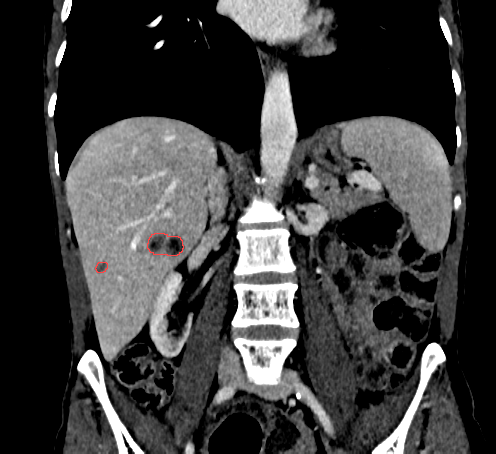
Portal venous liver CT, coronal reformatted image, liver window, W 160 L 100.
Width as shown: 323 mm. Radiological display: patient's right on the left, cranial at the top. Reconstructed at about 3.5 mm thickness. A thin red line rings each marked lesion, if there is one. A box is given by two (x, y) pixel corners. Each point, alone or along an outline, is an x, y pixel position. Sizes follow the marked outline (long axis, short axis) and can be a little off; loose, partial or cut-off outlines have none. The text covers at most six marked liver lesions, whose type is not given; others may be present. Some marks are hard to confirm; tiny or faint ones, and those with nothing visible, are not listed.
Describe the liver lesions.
This plane shows two marked liver lesions. (1) 23 x 13 mm ovoid poorly enhancing, hypoattenuating lesion in the right lobe, at (159, 243). (2) Hypoattenuating focal lesion, 7 mm, in the right hepatic lobe, at (101, 267). Lesion 2 is too small to characterize.
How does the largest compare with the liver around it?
Lesion 1 measures about 55 HU against about 110 HU in the liver around it.